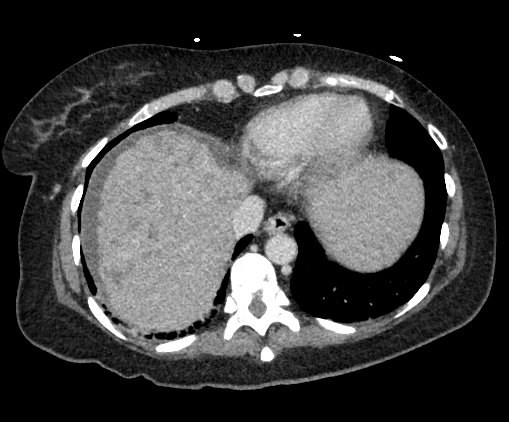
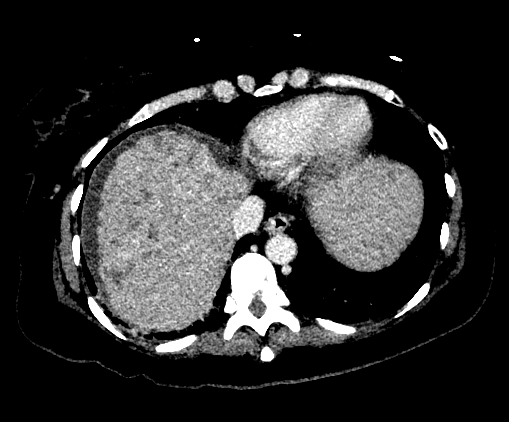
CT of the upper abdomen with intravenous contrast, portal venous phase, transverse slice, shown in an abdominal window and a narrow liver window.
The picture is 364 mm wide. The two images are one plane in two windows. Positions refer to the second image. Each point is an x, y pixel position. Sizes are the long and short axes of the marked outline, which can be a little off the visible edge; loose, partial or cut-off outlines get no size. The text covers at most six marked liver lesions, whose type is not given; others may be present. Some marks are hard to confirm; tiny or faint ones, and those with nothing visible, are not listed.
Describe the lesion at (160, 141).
Mildly hypoattenuating lesion in the liver. It measures about 75 HU against about 90 HU in the liver around it.
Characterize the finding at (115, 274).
Hypoattenuating lesion in the right lobe, posteriorly. It is hypoattenuating to the liver parenchyma by about 35 HU (60 versus 95 HU).